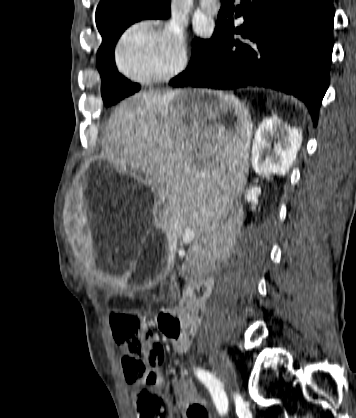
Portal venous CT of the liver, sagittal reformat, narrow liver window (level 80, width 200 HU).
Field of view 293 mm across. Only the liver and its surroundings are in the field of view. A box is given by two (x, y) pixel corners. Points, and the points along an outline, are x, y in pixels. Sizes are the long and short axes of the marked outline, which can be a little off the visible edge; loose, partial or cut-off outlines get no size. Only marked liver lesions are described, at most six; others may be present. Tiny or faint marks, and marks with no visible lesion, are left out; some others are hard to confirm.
On this image: This plane shows two marked liver lesions. (1) Large hypoattenuating mass lesion, in the liver, at (121, 207). (2) Large mildly hypoattenuating lesion, in the liver, at (194, 118). Lesion 1 is hypoattenuating to the liver parenchyma by about 55 HU (30 versus 85 HU).
IMPRESSION: Multiple liver lesions.